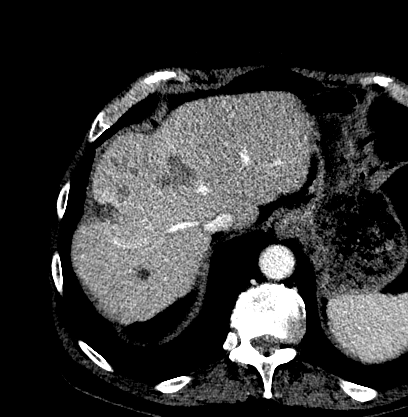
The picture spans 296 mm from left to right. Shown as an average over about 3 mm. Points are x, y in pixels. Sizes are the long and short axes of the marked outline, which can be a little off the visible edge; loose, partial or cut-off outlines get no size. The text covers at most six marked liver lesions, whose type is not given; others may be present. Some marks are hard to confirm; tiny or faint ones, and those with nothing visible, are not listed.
Portal venous liver CT, transverse slice, liver window.
Four focal liver lesions are marked on this slice. (1) 2.8 x 2.3 cm hypoattenuating lesion in the liver, at (178, 174). (2) 1.6 x 1.1 cm ovoid hypoattenuating, poorly enhancing lesion in the right lobe, at (107, 211). (3) 0.9 cm hypoattenuating focal lesion in the right lobe, toward the back, at (143, 274). (4) Hypoattenuating lesion, 0.8 cm, in the right lobe, at (123, 192). Lesion 1 measures about 75 HU against about 105 HU in the liver around it.